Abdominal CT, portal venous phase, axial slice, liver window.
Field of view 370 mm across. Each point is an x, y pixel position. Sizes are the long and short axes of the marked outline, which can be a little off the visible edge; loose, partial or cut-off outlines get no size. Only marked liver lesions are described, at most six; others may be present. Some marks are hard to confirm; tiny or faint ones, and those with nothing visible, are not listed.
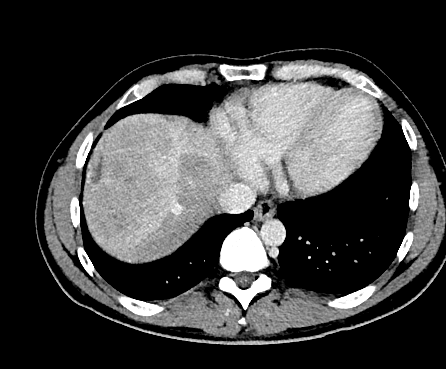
Findings: Large lobulated almost isoattenuating mass mainly in the right lobe. It measures about 80 HU against about 85 HU in the liver around it. It could be a cluster of lesions or two adjacent lesions that have merged. Location on the image: (132, 183).
Summary: Large lobulated almost isoattenuating mass mainly in the right lobe on this slice.